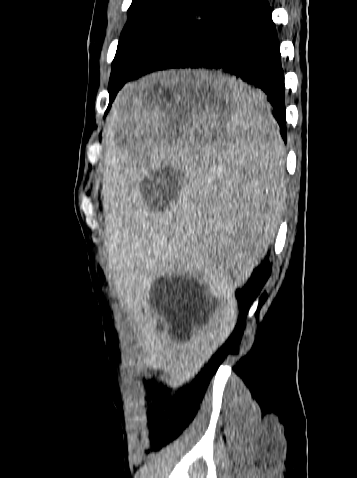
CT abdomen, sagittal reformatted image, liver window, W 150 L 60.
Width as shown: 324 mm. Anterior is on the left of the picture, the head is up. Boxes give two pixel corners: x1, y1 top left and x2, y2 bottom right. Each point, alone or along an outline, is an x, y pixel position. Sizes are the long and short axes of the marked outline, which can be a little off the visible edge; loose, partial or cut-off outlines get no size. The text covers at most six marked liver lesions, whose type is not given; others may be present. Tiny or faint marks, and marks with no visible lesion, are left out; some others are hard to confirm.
{"findings": "This plane shows at least two marked liver lesions. (1) Large lobulated faintly hypoattenuating mass, in the right liver lobe, at (164, 118). (2) 6.7 x 6.1 cm hypoattenuating lesion in the right lobe, within x1=149 y1=273 x2=220 y2=343.", "appearance": "Lesion 1 is hypoattenuating to the liver parenchyma by about 15 HU (60 versus 75 HU). It may consist of adjoining lesions.", "impression": "Multiple liver lesions in the right lobe."}